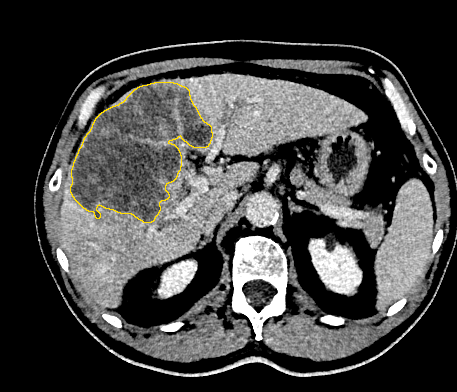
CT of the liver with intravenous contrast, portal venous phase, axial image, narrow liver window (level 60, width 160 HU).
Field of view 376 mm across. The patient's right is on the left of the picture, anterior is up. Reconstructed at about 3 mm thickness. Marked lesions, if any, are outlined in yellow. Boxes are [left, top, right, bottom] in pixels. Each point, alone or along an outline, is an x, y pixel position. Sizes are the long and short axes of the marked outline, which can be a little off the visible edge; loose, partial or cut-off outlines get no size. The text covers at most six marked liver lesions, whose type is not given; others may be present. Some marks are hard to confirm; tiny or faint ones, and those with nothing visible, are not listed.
- Findings: A lobulated hypoattenuating, poorly enhancing mass is seen mostly in the right hepatic lobe; it measures about 129 x 84 mm overall on this slice.
- Appearance: Its attenuation is about 40 HU; the adjacent liver is about 80 HU. It could be a cluster of lesions or two adjacent lesions that have merged.
- Impression: Lobulated hypoattenuating, poorly enhancing mass, 12.9 cm, mostly in the right hepatic lobe.